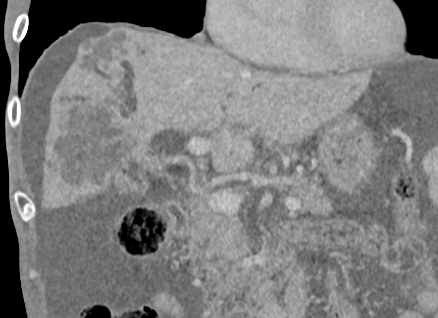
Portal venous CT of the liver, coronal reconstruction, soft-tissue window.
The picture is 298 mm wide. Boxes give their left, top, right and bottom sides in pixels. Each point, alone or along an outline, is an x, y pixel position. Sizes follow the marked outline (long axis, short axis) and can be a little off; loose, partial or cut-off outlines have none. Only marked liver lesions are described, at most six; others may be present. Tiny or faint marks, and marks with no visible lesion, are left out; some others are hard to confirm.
- Findings: Two marked liver lesions are seen on this plane. (1) Large hypoattenuating lesion, in the right liver lobe, at (93, 144). (2) 3.8 x 2.0 cm ovoid poorly enhancing, hypoattenuating mass in the right liver lobe, outline (112, 31) (124, 32) (125, 40) (123, 52) (103, 67) (98, 68) (96, 71) (87, 71) (81, 68) (79, 62) (83, 54) (87, 52) (85, 46) (86, 43) (93, 38) (102, 37) (103, 35) (109, 34).
- Appearance: Lesion 1 is hypoattenuating to the liver parenchyma by about 40 HU (50 versus 90 HU). It is partially enhancing, ranging from about 30 to 85 HU.
- Impression: Two liver lesions in the right lobe on this plane.